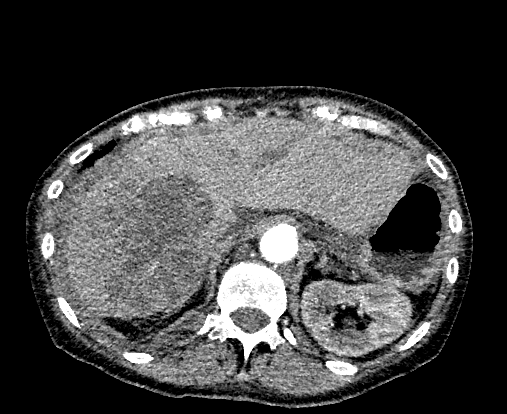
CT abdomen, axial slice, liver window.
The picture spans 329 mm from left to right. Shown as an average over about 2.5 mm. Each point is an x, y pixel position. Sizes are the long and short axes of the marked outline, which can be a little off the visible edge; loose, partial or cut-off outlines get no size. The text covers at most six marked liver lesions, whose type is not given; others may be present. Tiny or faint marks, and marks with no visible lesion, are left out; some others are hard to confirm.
On this image: A large lobulated mass is seen mostly in the right hepatic lobe. It could be a cluster of lesions or two adjacent lesions that have merged. It lies at (160, 216).
IMPRESSION: Large lobulated mass mostly in the right hepatic lobe.